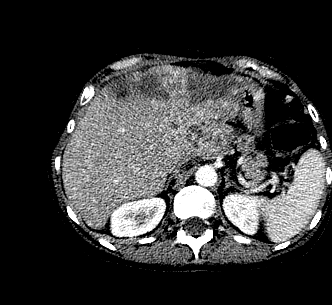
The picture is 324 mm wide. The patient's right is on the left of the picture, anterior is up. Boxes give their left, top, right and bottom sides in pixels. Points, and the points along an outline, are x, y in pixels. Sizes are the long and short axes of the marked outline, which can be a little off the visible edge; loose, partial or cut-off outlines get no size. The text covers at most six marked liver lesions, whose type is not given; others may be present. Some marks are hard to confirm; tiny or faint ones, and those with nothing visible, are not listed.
CT abdomen, axial image, liver window, W 160 L 80.
On this image: There are three marked areas on this slice; they are parts of two liver lesions. (1a) Hypoattenuating part, 5.9 x 2.7 cm, in the liver, within left=109, top=74, right=168, bottom=100. (1b) Hypoattenuating part, 4.8 x 2.6 cm, in the left liver lobe, within left=186, top=75, right=234, bottom=102. (2) Lobulated hypoattenuating focal lesion in the liver, at (198, 134). Part 1a measures about 50 HU against about 80 HU in the liver around it.
Conclusion: Multiple liver lesions, up to 5.9 cm here. All are hypoattenuating to the liver.